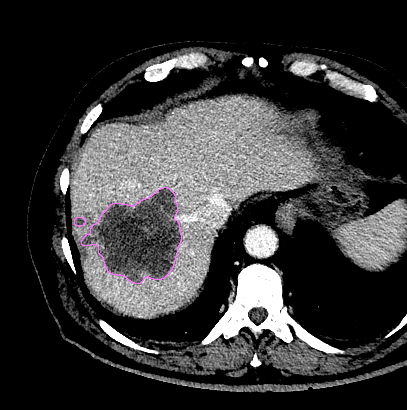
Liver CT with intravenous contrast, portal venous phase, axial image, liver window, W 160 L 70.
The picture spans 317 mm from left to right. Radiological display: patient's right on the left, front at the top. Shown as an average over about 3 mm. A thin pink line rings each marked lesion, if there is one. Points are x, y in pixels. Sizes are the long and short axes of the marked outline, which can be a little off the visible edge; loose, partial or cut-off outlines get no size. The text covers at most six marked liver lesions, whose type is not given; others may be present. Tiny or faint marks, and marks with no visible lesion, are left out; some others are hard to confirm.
One marked liver lesion appears as two separate parts on this slice. (1a) Poorly enhancing, hypoattenuating part, 8.1 x 6.6 cm, in the right hepatic lobe, at (139, 241). (1b) Hypoattenuating part, 0.8 x 0.6 cm, in the right lobe, at (79, 221). Part 1a's attenuation is about 35 HU; the adjacent liver is about 95 HU.